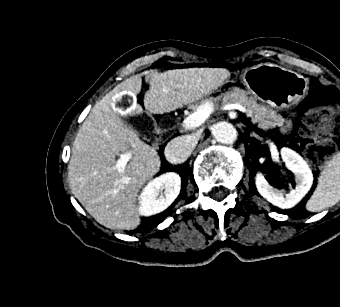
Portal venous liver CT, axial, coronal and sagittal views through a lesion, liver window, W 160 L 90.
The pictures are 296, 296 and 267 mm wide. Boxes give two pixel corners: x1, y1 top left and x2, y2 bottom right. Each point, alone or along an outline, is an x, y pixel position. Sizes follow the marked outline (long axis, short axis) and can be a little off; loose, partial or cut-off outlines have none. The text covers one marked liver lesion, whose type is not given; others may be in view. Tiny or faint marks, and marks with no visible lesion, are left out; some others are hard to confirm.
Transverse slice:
A poorly enhancing, hypoattenuating focal lesion is seen in the right liver lobe, toward the front. It is hypoattenuating to the liver parenchyma by about 65 HU (50 versus 115 HU). Its margin is well defined. It lies at (124, 102).
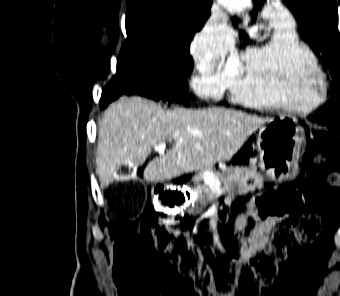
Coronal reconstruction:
15 x 12 mm. Outline: 122,163 125,163 126,165 130,165 130,167 132,168 132,171 129,174 129,176 118,176 118,174 116,173 117,165 121,165.
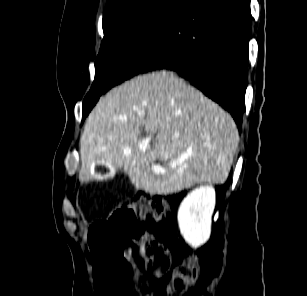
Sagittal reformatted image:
Location on the image: (102, 170).
Conclusion: Poorly enhancing, hypoattenuating focal lesion in the right liver lobe.